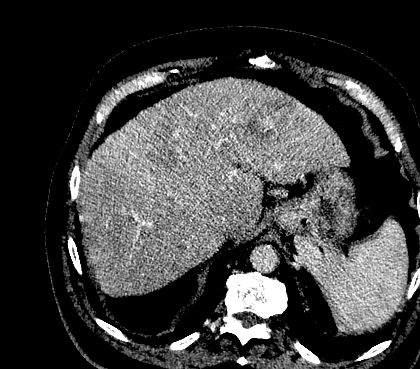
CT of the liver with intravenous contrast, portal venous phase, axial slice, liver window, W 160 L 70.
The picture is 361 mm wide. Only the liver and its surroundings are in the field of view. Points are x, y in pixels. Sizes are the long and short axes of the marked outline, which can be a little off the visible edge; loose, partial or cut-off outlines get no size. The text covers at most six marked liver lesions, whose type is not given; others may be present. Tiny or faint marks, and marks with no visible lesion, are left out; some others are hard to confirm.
On this image: This slice shows at least two marked liver lesions. (1) Slightly hypoattenuating mass lesion in the left lobe, at (262, 123). (2) Hypoattenuating focal lesion in the liver, at (166, 125). Lesion 1's attenuation is about 75 HU; the adjacent liver is about 90 HU.
IMPRESSION: Multiple liver lesions.